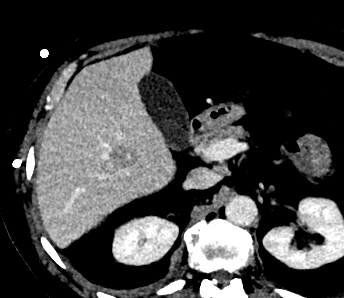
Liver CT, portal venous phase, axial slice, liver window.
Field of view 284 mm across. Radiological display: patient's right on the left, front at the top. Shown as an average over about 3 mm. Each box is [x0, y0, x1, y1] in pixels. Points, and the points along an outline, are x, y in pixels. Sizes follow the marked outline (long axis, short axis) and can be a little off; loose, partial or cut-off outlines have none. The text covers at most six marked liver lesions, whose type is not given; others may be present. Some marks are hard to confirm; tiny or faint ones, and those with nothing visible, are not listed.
FINDINGS: Hypoattenuating focal lesion in the right lobe, about 23 x 17 mm. It is hypoattenuating to the liver parenchyma by about 20 HU (85 versus 105 HU). It lies within [110, 146, 137, 168].
Impression: Hypoattenuating focal lesion in the right lobe, up to 2.3 cm here.